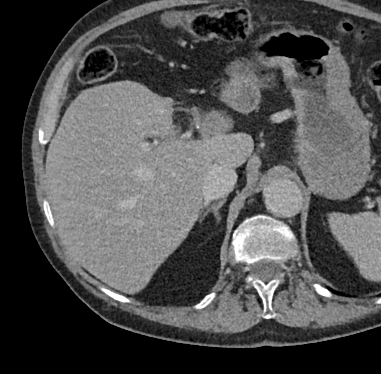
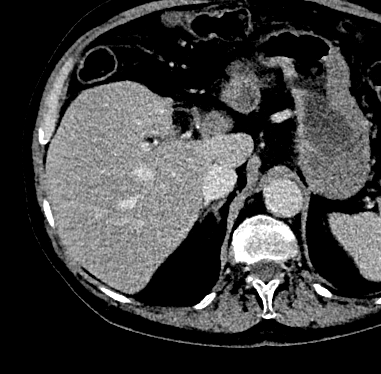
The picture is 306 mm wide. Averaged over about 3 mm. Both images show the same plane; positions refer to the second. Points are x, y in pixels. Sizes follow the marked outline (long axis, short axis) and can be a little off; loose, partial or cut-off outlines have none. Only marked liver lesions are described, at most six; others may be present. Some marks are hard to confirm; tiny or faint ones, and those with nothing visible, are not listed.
Liver CT, axial image, soft-tissue window, then liver window.
This slice shows a hypoattenuating lesion in the liver, subcapsular, about 2.3 x 1.8 cm. Its attenuation is about 50 HU; the adjacent liver is about 70 HU. Position: (212, 123).